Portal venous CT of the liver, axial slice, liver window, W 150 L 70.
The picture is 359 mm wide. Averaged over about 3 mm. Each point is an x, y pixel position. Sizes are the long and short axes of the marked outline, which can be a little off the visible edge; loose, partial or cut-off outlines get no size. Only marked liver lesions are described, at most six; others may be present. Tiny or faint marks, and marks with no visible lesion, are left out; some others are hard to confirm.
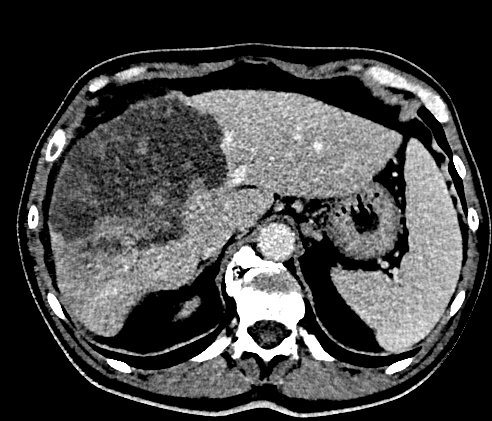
Description: This slice shows a poorly enhancing, hypoattenuating lesion mainly in the right lobe, about 14.4 x 9.9 cm. It is hypoattenuating to the liver parenchyma by about 50 HU (35 versus 85 HU).
Summary: Poorly enhancing, hypoattenuating lesion mainly in the right lobe, up to 14.4 cm here.